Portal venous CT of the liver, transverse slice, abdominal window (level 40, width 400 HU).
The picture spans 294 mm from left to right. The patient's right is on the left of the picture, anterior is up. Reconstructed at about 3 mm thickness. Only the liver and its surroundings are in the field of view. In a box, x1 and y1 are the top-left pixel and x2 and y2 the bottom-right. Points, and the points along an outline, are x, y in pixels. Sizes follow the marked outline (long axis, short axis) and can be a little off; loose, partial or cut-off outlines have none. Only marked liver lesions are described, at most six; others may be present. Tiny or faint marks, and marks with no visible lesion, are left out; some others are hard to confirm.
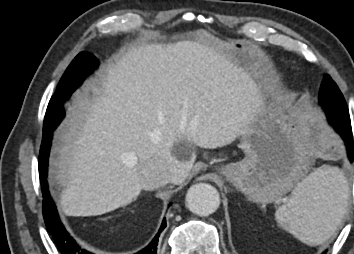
There is a round hypoattenuating lesion in the liver, measuring about 21 x 19 mm. It measures about 15 HU against about 105 HU in the liver around it. It is well circumscribed. Outline: 183,138 190,141 195,147 195,150 189,160 179,160 171,152 173,144.